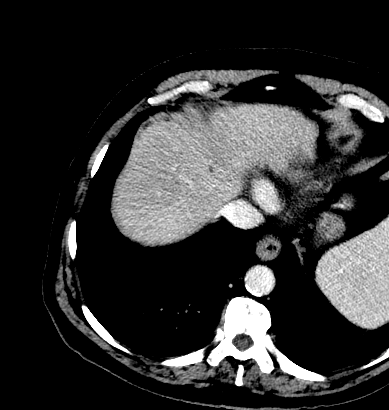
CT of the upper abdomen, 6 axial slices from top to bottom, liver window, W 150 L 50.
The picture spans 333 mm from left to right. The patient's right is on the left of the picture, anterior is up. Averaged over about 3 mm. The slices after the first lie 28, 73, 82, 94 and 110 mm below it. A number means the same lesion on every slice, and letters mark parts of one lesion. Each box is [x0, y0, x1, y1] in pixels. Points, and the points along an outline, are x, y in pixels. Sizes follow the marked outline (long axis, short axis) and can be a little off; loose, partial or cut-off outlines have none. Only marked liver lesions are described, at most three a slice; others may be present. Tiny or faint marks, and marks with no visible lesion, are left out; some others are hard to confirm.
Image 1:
(1) Hypoattenuating lesion in the left hepatic lobe, about 0.4 cm. It is too small to characterize. Location on the image: [209, 167, 212, 171].
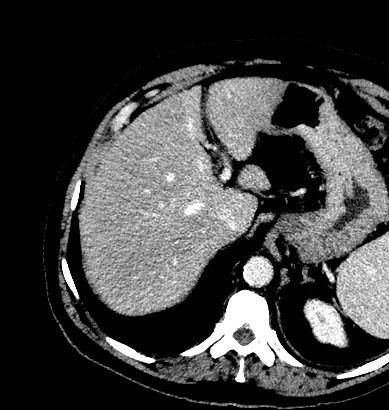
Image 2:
No liver lesion is outlined on this slice. Liver attenuation is about 70 HU.
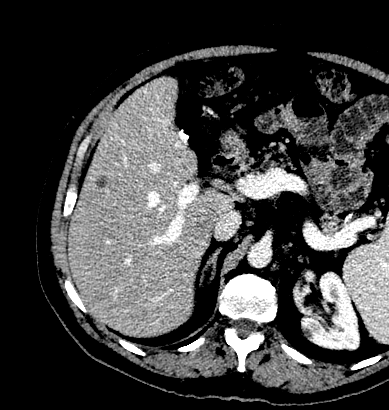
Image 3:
(2) There is a rounded hypoattenuating focal lesion in the right liver lobe, measuring about 1.0 x 0.9 cm. Its attenuation is about 25 HU; the adjacent liver is about 70 HU. Its bounding box is [96, 176, 106, 187].
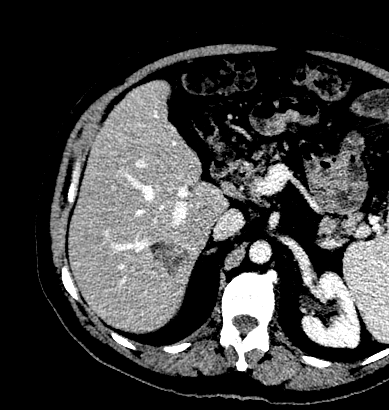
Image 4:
(3) Hypoattenuating mass in the right hepatic lobe, about 3.3 x 2.2 cm. Its attenuation is about 40 HU; the adjacent liver is about 70 HU. Position: [150, 241, 186, 273].
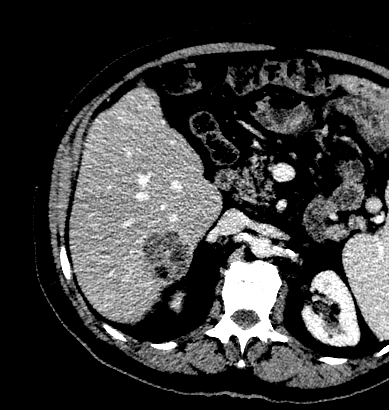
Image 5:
(3) Round hypoattenuating mass lesion in the right liver lobe, about 4.4 x 4.0 cm. It is hypoattenuating to the liver parenchyma by about 35 HU (35 versus 70 HU). Its attenuation is heterogeneous, from about -5 to 60 HU. It lies within [143, 232, 189, 279].
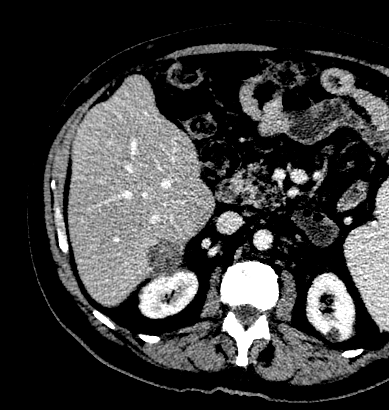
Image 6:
(3) This slice shows a round hypoattenuating mass in the right lobe, about 3.2 x 2.9 cm. It is hypoattenuating to the liver parenchyma by about 40 HU (35 versus 75 HU). Position: [147, 240, 180, 275].
Impression: The scan holds three marked liver lesions in both lobes. The largest has a longest axial diameter of 46 mm over all slices, spans 40 mm from top to bottom and holds about 33 mL.